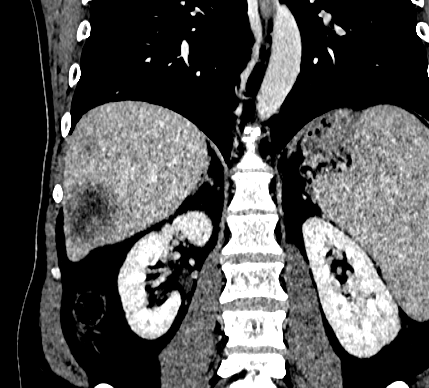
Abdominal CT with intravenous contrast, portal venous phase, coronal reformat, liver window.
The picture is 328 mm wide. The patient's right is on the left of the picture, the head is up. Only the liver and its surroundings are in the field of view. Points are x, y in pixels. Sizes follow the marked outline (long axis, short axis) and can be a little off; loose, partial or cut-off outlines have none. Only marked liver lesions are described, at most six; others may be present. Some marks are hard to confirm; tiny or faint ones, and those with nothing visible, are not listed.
On this image: This plane shows a hypoattenuating lesion in the right hepatic lobe, about 52 x 43 mm. It measures about 45 HU against about 85 HU in the liver around it. It is partially enhancing, ranging from about 15 to 70 HU.
Impression: Hypoattenuating lesion, 5.2 cm, in the right hepatic lobe.